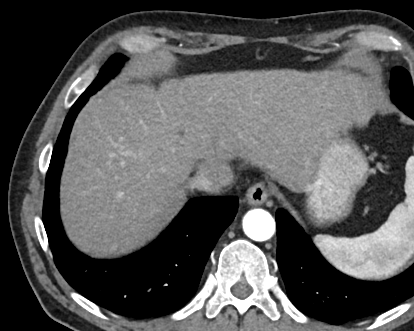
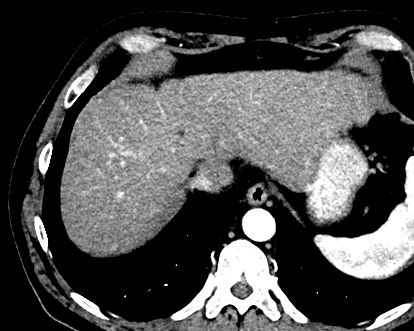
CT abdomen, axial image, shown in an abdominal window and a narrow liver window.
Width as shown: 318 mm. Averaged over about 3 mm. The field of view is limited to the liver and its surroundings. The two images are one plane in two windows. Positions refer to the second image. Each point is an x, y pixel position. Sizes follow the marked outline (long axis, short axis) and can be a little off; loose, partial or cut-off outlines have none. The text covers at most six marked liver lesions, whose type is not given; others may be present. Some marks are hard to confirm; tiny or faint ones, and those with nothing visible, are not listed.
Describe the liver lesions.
This slice shows a hypoattenuating lesion in the liver, about 0.5 cm. At this size it is too small to characterize.
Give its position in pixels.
Position: (181, 132).